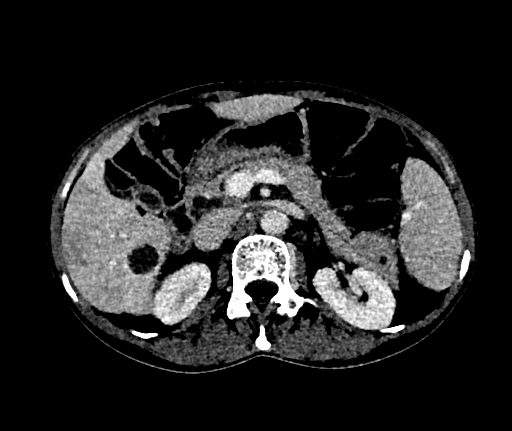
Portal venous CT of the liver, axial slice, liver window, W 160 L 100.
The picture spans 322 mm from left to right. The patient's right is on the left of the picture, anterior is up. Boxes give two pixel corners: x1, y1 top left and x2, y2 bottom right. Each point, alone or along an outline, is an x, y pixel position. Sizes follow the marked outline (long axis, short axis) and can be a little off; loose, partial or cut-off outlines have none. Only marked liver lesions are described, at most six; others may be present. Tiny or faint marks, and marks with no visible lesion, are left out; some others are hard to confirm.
Findings: This slice shows a hypoattenuating focal lesion in the right liver lobe, about 20 by 18 mm. It is hypoattenuating to the liver parenchyma by about 90 HU (25 versus 115 HU). It is well circumscribed. Outline: 145,244 148,244 156,251 157,261 149,271 137,273 133,271 129,265 129,255 134,249.
IMPRESSION: Hypoattenuating focal lesion, 2.0 cm, in the right liver lobe.